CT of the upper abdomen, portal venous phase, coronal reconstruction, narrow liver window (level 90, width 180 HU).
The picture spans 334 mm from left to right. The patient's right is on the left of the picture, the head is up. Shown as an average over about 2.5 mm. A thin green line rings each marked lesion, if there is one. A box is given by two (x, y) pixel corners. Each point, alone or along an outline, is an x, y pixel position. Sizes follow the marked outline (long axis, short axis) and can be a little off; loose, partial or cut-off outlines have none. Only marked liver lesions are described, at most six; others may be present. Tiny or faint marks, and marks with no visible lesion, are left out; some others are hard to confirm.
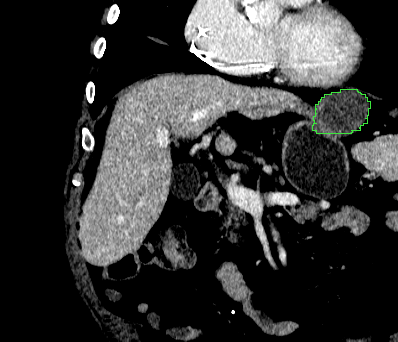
Description: Hypoattenuating, poorly enhancing lesion in the left hepatic lobe, about 52 by 36 mm. It measures about 45 HU against about 105 HU in the liver around it.
Impression: Hypoattenuating, poorly enhancing lesion, 5.2 cm, in the left hepatic lobe.